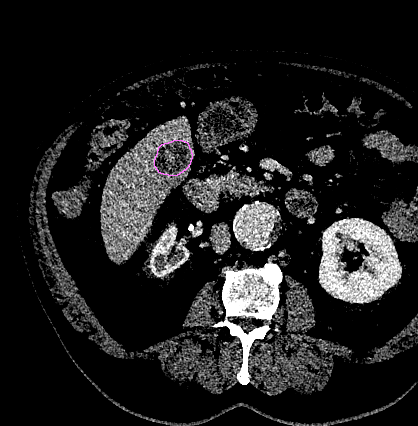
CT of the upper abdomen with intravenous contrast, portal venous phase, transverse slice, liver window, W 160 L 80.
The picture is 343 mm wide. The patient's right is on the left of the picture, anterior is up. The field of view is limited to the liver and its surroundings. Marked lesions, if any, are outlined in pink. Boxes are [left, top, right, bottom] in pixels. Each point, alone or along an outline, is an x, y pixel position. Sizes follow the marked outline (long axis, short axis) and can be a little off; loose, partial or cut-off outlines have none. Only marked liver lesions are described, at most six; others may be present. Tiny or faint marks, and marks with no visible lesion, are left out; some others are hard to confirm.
- Findings: This slice shows a round hypoattenuating, poorly enhancing mass in the liver, about 32 by 27 mm.
- Appearance: It is hypoattenuating to the liver parenchyma by about 45 HU (35 versus 80 HU).
- Impression: Round hypoattenuating, poorly enhancing mass in the liver, up to 3.2 cm here.